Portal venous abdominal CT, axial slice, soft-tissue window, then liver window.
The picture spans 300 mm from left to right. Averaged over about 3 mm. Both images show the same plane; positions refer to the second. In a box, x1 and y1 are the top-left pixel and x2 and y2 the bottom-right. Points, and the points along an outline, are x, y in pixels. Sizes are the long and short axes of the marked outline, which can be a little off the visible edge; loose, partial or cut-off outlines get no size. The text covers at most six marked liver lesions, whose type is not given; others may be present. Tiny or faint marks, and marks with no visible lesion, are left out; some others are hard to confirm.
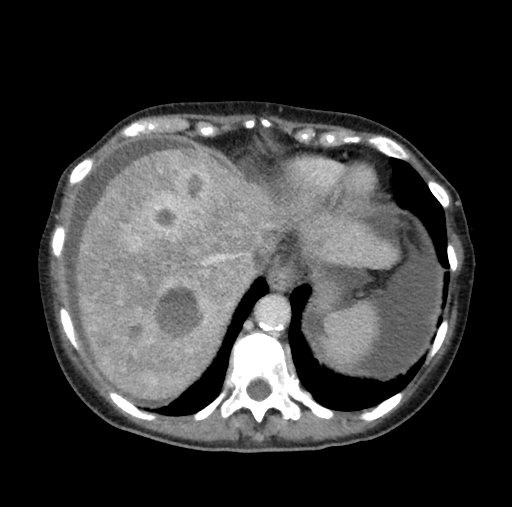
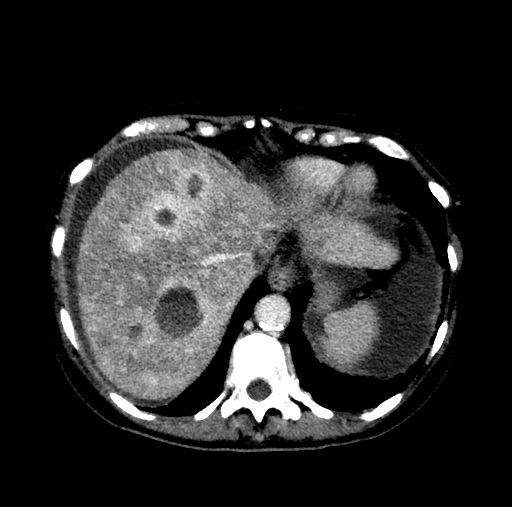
- Findings: This slice shows at least five marked liver lesions. (1) Rounded hypoattenuating mass, 3.0 x 2.8 cm, mostly in the right hepatic lobe, within x1=155 y1=287 x2=202 y2=336. (2) Lesion, 1.9 x 1.9 cm, in the liver, within x1=147 y1=199 x2=178 y2=230. (3) Rounded hypoattenuating focal lesion, 1.4 x 1.2 cm, in the liver, within x1=185 y1=174 x2=204 y2=197. (4) 0.9 x 0.7 cm hypoattenuating lesion in the right liver lobe, within x1=129 y1=326 x2=141 y2=339. (5) Hypoattenuating focal lesion, in the right liver lobe, at (104, 342).
- Appearance: Lesion 1 measures about 35 HU against about 100 HU in the liver around it. It is well defined.
- Impression: Multiple liver lesions, up to 3.0 cm here.